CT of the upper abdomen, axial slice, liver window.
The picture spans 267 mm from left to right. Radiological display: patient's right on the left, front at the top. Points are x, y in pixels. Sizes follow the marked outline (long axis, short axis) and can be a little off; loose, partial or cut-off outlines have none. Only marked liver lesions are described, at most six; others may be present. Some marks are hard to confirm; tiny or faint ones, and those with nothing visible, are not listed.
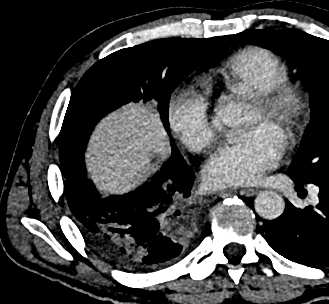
{"findings": "Rounded hypoattenuating lesion in the right liver lobe. It is larger on the slices below.", "appearance": "It is hypoattenuating to the liver parenchyma by about 35 HU (55 versus 90 HU).", "position": "(155, 159).", "impression": "Rounded hypoattenuating lesion in the right liver lobe on this slice."}